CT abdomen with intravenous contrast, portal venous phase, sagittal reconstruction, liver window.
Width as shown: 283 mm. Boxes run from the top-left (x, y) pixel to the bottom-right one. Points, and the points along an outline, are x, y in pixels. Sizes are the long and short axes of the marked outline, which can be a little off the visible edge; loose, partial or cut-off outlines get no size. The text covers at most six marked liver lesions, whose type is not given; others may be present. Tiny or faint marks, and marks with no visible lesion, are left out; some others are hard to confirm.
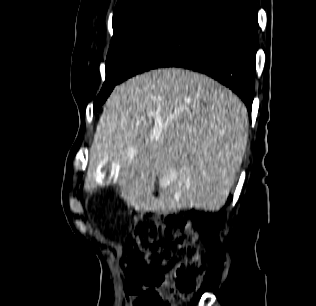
Two marked liver lesions are seen on this plane. (1) Almost isoattenuating lesion in the right hepatic lobe, anteriorly, at (109, 171). (2) Hypoattenuating focal lesion in the right hepatic lobe, at (156, 193). Lesion 1's attenuation is about 100 HU; the adjacent liver is about 105 HU.